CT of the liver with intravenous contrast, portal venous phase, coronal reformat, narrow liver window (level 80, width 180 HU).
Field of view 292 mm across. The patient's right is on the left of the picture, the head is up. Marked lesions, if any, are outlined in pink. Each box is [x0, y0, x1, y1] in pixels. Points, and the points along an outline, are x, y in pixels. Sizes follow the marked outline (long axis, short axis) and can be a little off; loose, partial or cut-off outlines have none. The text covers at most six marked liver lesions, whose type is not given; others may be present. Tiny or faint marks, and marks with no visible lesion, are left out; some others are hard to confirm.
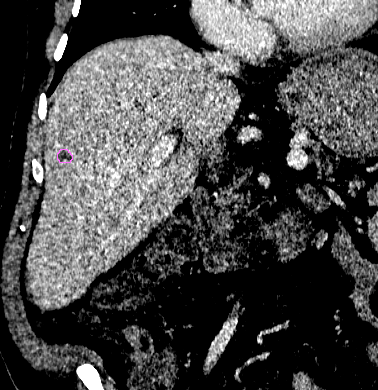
FINDINGS: There is a round hypoattenuating lesion in the right hepatic lobe, measuring about 11 by 10 mm. It measures about 35 HU against about 95 HU in the liver around it. Its margin is well defined.
Conclusion: Round hypoattenuating lesion, 1.1 cm, in the right hepatic lobe.